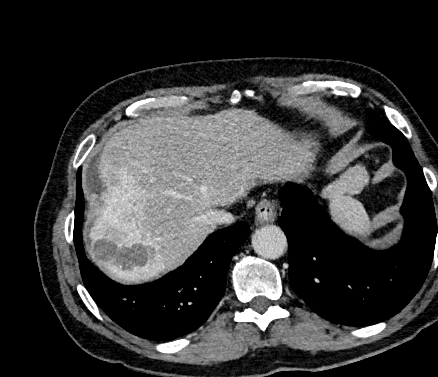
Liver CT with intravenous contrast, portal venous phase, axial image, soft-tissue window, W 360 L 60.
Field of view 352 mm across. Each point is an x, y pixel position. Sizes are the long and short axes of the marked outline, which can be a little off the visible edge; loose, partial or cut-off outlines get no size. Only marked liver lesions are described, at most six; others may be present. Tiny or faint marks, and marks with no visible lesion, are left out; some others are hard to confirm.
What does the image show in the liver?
There is a lobulated hypoattenuating, poorly enhancing mass in the right hepatic lobe, toward the back, measuring about 50 x 25 mm overall.
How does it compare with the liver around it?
Its attenuation is about 55 HU; the adjacent liver is about 130 HU. It may consist of adjoining lesions.